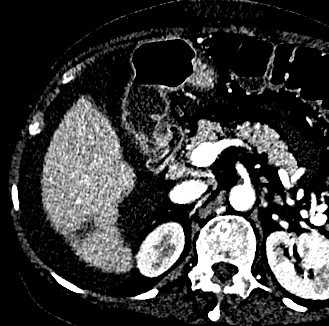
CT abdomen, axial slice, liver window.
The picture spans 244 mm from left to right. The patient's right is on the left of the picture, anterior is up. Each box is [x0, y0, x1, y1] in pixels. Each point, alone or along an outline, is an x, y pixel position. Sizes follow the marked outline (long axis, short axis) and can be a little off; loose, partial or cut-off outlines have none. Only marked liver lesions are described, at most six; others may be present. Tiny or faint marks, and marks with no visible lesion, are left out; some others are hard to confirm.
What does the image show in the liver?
There is an ovoid hypoattenuating lesion in the right hepatic lobe, toward the back. This slice passes near its lower end.
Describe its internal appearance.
It measures about 60 HU against about 115 HU in the liver around it.
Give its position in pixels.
Location on the image: (86, 229).